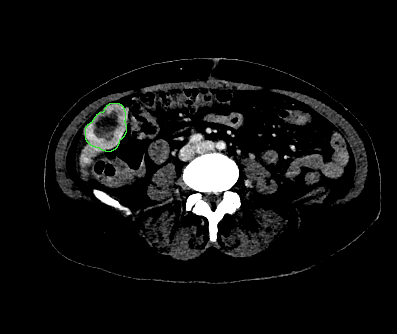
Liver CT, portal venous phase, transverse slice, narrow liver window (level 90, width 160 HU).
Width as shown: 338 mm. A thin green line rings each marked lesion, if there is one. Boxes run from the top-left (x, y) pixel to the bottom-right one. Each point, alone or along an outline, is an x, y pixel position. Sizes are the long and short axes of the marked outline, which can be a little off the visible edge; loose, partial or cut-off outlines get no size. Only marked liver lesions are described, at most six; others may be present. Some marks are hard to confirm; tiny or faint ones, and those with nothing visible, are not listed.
Ovoid lesion in the right hepatic lobe, toward the front, about 4.2 x 3.0 cm. It enhances only in part, measuring from about 15 to 130 HU.